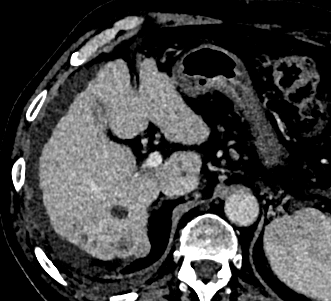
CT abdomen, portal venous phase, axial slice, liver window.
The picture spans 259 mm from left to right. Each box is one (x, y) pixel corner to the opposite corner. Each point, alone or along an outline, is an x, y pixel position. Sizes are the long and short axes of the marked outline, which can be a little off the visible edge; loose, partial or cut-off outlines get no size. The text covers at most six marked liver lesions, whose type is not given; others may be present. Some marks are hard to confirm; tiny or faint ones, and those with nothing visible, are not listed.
- Findings: This slice shows at least four marked liver lesions. (1) 1.6 x 1.2 cm oval hypoattenuating lesion in the right lobe, toward the back, within (113, 235) to (133, 250). (2) 1.4 x 1.0 cm hypoattenuating lesion in the right liver lobe, toward the back, within (110, 206) to (127, 218). (3) 0.9 x 0.7 cm hypoattenuating focal lesion in the right hepatic lobe, posteriorly, within (80, 233) to (88, 243). (4) Hypoattenuating focal lesion, in the right liver lobe, posteriorly, at (75, 226). This slice passes near its upper end. At this size, lesion 3 is too small to characterize.
- Appearance: Lesion 1's attenuation is about 60 HU; the adjacent liver is about 90 HU.
- Impression: Multiple liver lesions in the right lobe, up to 1.6 cm here. All are hypoattenuating to the liver.